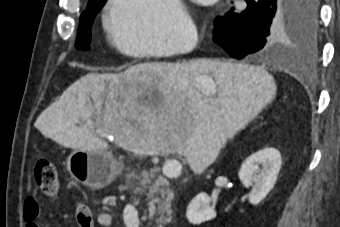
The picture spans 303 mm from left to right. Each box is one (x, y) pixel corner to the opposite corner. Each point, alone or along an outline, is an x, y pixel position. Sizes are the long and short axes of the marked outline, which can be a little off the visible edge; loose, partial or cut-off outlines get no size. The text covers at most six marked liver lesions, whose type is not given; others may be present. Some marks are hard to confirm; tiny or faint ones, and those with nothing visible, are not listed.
Abdominal CT, portal venous phase, sagittal reformat, soft-tissue window, W 400 L 50.
A round hypoattenuating mass is seen in the liver; it measures about 8.9 x 7.5 cm on this plane. It is hypoattenuating to the liver parenchyma by about 25 HU (75 versus 100 HU). It shows heterogeneous contrast enhancement, from about 40 to 95 HU. Position: (98, 68) to (196, 154).